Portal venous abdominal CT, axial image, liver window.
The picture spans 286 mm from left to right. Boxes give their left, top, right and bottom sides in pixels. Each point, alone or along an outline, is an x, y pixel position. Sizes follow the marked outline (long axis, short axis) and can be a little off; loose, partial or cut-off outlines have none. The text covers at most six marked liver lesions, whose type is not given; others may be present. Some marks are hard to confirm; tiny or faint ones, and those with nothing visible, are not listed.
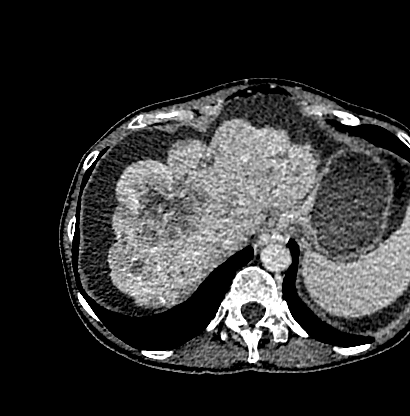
FINDINGS: This slice shows two marked liver lesions. (1) Large lobulated hypoattenuating mass lesion mostly in the right hepatic lobe, at (157, 207). (2) Hypoattenuating lesion, in the liver, at (208, 160). Lesion 1's attenuation is about 85 HU; the adjacent liver is about 105 HU. It is partially enhancing, ranging from about 35 to 125 HU. It could be a cluster of lesions or two adjacent lesions that have merged.
Summary: Two liver lesions on this slice.